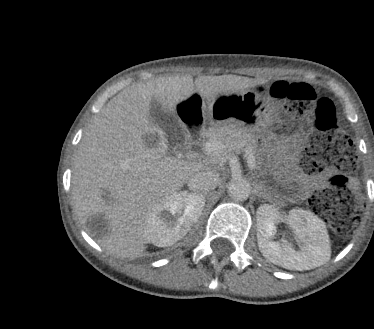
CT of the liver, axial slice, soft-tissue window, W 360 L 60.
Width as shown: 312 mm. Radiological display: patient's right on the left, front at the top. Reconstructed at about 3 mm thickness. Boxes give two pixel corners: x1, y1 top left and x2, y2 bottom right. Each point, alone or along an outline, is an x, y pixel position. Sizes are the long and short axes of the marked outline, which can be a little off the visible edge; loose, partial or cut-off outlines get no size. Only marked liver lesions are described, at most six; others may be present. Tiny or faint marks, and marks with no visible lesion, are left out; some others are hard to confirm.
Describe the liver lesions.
Three focal liver lesions are marked on this slice. (1) Hypoattenuating lesion, 25 x 22 mm, in the right lobe, posteriorly, outline 97,212 102,212 105,214 109,220 110,229 105,236 100,239 94,240 89,237 87,234 85,229 85,222 88,216. (2) Rounded hypoattenuating lesion, 16 x 15 mm, in the liver, outline 154,131 160,135 160,142 157,147 150,148 144,144 142,136 145,133. (3) Oval hypoattenuating focal lesion in the right hepatic lobe, at (107, 196). It is larger on the slices above.
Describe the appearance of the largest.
Lesion 1 is hypoattenuating to the liver parenchyma by about 55 HU (35 versus 90 HU).